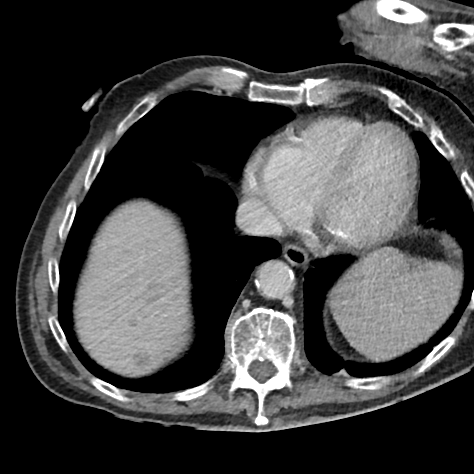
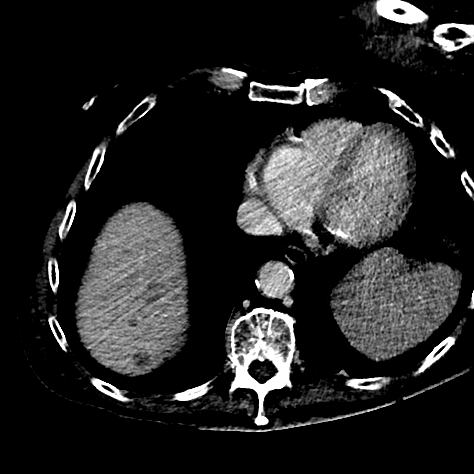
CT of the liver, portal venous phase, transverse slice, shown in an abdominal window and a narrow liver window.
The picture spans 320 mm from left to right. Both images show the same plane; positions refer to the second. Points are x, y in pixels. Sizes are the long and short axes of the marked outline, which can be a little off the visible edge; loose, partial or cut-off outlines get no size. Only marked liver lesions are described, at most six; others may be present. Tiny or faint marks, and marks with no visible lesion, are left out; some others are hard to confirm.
A hypoattenuating lesion is seen in the right hepatic lobe, posteriorly; it measures about 13 by 10 mm on this slice. It is hypoattenuating to the liver parenchyma by about 30 HU (75 versus 105 HU). Location on the image: (144, 356).